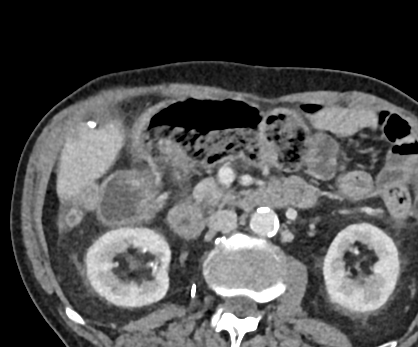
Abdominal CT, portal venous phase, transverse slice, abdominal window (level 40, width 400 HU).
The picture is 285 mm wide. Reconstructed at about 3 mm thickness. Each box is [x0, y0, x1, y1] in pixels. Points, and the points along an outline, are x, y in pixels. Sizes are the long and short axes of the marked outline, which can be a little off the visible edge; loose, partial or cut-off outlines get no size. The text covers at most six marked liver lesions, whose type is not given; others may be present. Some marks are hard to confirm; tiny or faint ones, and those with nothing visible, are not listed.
There is a hypoattenuating focal lesion in the right liver lobe, measuring about 0.6 cm. It is too small to characterize. Location on the image: [72, 131, 78, 139].